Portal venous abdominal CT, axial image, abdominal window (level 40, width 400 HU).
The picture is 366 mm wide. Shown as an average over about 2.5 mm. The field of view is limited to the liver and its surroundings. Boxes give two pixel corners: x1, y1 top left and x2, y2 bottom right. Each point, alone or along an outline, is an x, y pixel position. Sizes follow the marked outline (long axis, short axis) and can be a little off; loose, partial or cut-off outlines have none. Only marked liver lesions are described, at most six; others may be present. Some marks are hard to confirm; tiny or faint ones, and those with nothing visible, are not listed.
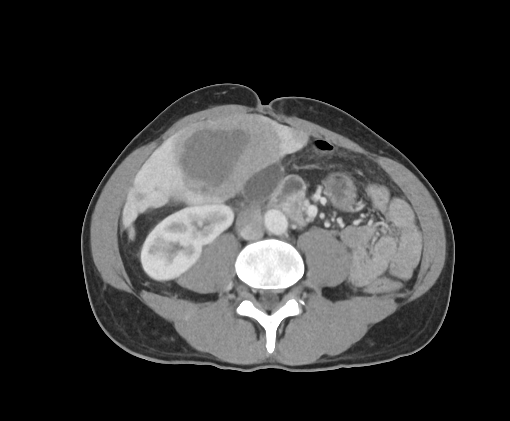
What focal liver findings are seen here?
This slice shows two marked liver lesions. (1) Large poorly enhancing, hypoattenuating mass, in the liver, at (209, 157). (2) Lesion, in the right hepatic lobe, at (138, 196). This slice passes near its lower end.
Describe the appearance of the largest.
Lesion 1 is hypoattenuating to the liver parenchyma by about 45 HU (50 versus 95 HU).